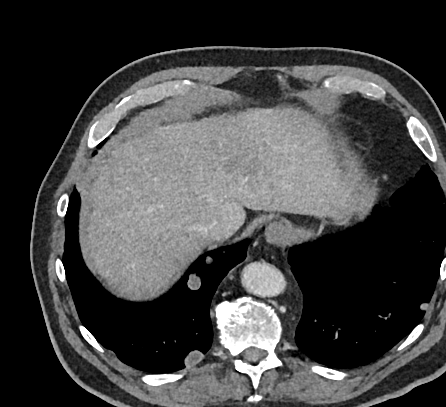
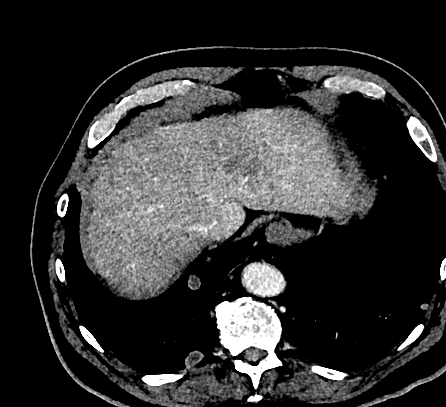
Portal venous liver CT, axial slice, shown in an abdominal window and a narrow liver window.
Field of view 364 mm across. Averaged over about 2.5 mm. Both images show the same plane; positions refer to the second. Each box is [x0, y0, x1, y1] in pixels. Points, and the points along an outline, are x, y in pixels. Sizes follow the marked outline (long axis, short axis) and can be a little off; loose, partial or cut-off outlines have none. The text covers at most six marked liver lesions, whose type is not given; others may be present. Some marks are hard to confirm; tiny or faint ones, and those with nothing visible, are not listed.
- Findings: There is a slightly hypoattenuating lesion in the left hepatic lobe.
- Appearance: It measures about 75 HU against about 85 HU in the liver around it.
- Position: (237, 154).
- Impression: Slightly hypoattenuating lesion in the left hepatic lobe on this slice.